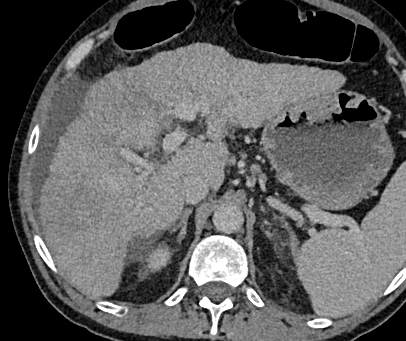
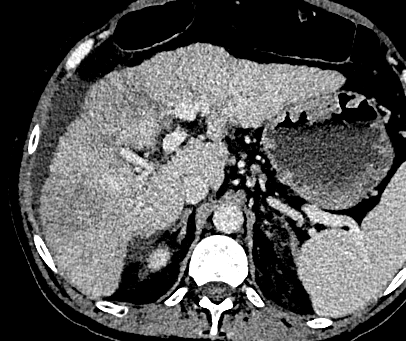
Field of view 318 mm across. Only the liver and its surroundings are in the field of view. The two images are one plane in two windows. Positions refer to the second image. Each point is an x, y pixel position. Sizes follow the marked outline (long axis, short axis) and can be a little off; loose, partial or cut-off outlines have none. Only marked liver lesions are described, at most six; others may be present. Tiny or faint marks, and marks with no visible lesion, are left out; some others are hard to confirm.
Liver CT, portal venous phase, transverse slice, shown in an abdominal window and a narrow liver window.
Findings: Two focal liver lesions are marked on this slice. (1) Large heterogeneously enhancing lesion, in the liver, at (133, 103). (2) Lobulated slightly hypoattenuating lesion, in the right lobe, at (78, 197). Lesion 1 could be a cluster of lesions or two adjacent lesions that have merged.
Impression: Two liver lesions on this slice.